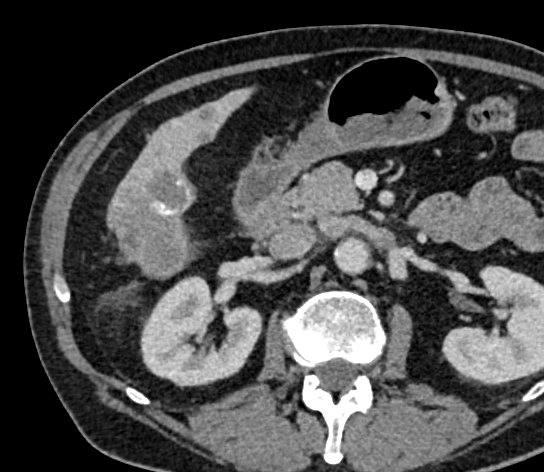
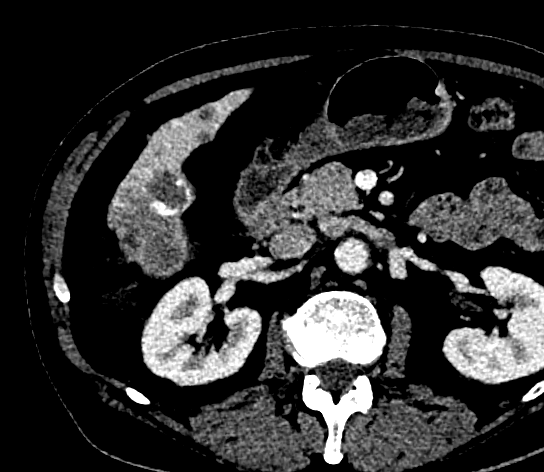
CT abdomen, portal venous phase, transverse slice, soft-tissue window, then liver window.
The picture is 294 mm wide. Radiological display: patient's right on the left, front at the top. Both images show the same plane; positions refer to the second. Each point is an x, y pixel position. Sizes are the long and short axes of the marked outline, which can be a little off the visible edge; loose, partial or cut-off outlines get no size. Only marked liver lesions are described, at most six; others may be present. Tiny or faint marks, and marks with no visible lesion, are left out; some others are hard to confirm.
Findings: This slice shows two marked liver lesions. (1) Lesion, in the right liver lobe, at (149, 224). This slice passes near its lower end. (2) Rounded hypoattenuating, poorly enhancing lesion, 10 by 9 mm, in the liver, abutting the liver capsule, at (207, 113). Lesion 1 enhances unevenly, from about 40 to 115 HU.
IMPRESSION: Two liver lesions on this slice.